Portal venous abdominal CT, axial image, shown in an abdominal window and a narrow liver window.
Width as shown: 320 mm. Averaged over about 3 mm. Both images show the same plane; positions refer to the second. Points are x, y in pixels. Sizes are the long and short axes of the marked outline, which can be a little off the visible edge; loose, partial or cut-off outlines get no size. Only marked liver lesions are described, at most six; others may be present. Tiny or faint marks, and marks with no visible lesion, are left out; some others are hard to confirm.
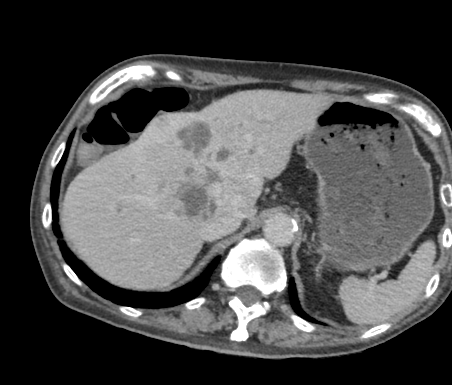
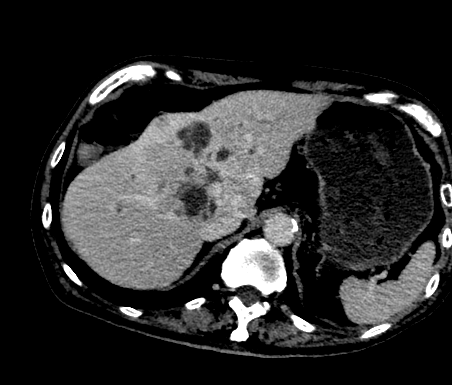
- Findings: Large lobulated hypoattenuating mass in the liver.
- Appearance: It measures about 85 HU against about 110 HU in the liver around it. It is partially enhancing, ranging from about 20 to 115 HU. Its outline is notched, as when neighboring lesions touch.
- Position: (196, 166).
- Impression: Large lobulated hypoattenuating mass in the liver on this slice.